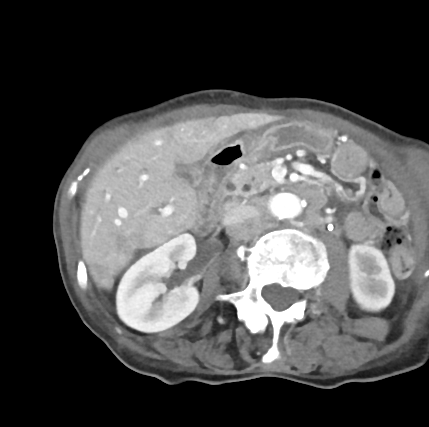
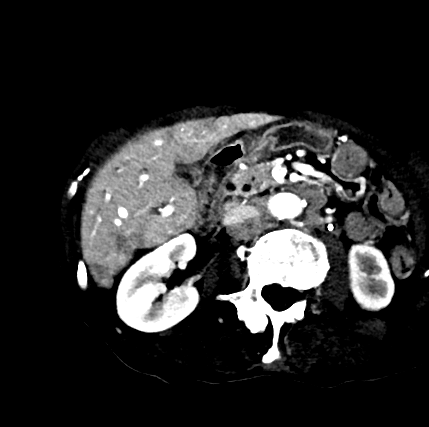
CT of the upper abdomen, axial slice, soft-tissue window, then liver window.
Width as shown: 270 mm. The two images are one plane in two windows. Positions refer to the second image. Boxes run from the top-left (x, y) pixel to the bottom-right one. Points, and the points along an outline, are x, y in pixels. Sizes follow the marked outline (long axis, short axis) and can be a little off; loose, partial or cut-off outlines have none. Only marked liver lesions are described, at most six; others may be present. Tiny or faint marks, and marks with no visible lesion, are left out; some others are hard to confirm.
- Findings: This slice shows two marked liver lesions. (1) Hypoattenuating lesion, in the right lobe, posteriorly, at (100, 269). (2) Hypoattenuating focal lesion, 9 mm, in the right liver lobe, within (114, 237) to (127, 250).
- Appearance: Lesion 1 is hypoattenuating to the liver parenchyma by about 30 HU (100 versus 130 HU).
- Impression: Two liver lesions in the right lobe on this slice.